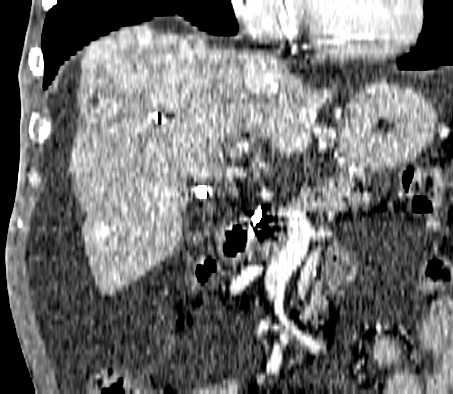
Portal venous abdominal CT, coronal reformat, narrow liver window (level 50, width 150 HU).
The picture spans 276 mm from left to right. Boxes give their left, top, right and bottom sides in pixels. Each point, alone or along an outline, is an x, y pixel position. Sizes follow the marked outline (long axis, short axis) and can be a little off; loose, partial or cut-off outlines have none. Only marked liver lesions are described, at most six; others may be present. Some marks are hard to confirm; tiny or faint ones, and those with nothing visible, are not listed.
{"findings": "This plane shows at least five marked areas, which belong to at least three liver lesions. (1a) Large part, in the liver, at (233, 80). (1b) Hyperattenuating part in the right liver lobe, subcapsular, at (123, 41). (2) Hyperattenuating lesion, 10 by 9 mm, in the right lobe, within left=93, top=226, right=108, bottom=240. (1c) 10 by 7 mm hyperattenuating part in the right liver lobe, within left=139, top=34, right=151, bottom=48. (3) Hypoattenuating focal lesion, in the right lobe, at (93, 100).", "impression": "Multiple liver lesions in both lobes."}